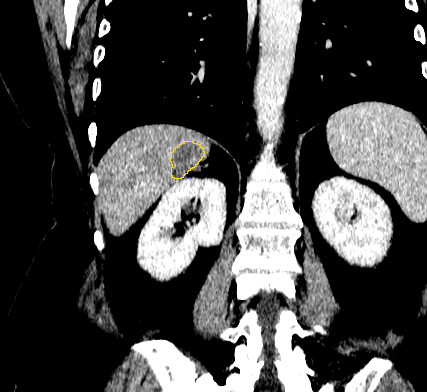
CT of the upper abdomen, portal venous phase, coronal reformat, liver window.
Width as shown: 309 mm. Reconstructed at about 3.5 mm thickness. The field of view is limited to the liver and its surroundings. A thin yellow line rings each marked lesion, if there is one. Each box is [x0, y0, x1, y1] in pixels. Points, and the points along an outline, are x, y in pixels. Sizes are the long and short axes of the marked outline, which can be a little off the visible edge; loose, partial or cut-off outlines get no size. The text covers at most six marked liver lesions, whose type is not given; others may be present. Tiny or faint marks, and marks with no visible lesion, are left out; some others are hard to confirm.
There is a hypoattenuating lesion in the right lobe, measuring about 2.9 x 1.8 cm. It is hypoattenuating to the liver parenchyma by about 20 HU (45 versus 65 HU).